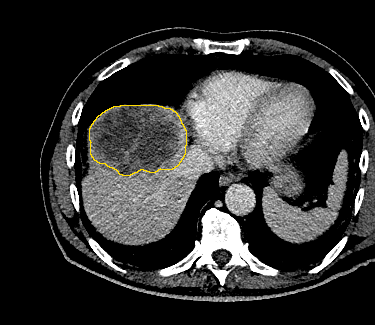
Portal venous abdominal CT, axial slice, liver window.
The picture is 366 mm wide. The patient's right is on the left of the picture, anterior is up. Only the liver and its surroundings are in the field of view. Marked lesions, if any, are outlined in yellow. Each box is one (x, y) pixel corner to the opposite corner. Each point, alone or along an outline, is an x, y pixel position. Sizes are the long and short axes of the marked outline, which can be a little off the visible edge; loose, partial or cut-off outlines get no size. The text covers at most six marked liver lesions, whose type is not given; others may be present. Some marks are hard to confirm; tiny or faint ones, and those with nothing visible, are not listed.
An ovoid poorly enhancing, hypoattenuating lesion is seen mainly in the right lobe, subcapsular; it measures about 95 x 69 mm on this slice. It measures about 45 HU against about 85 HU in the liver around it.